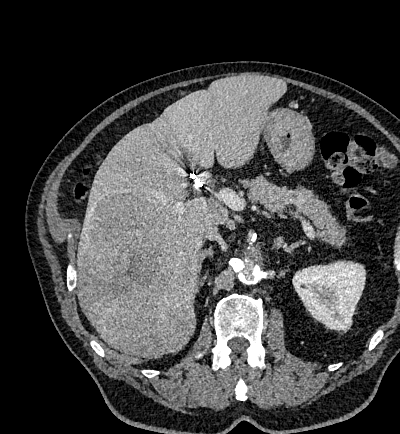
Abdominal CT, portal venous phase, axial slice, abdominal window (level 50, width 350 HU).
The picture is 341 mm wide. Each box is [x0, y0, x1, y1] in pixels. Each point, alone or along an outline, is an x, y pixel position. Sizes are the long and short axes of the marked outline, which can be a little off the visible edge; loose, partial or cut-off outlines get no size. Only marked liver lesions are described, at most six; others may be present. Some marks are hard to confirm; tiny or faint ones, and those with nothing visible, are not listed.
Findings: This slice shows a large hypoattenuating mass mostly in the right hepatic lobe, subcapsular. Its attenuation is about 75 HU; the adjacent liver is about 95 HU. Location on the image: (129, 293).
IMPRESSION: Large hypoattenuating mass mostly in the right hepatic lobe on this slice.